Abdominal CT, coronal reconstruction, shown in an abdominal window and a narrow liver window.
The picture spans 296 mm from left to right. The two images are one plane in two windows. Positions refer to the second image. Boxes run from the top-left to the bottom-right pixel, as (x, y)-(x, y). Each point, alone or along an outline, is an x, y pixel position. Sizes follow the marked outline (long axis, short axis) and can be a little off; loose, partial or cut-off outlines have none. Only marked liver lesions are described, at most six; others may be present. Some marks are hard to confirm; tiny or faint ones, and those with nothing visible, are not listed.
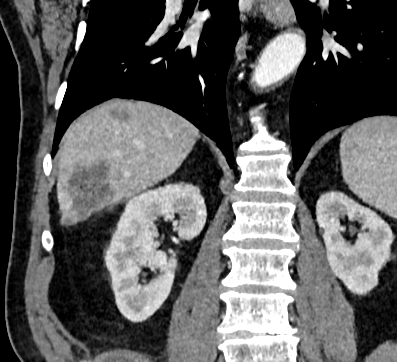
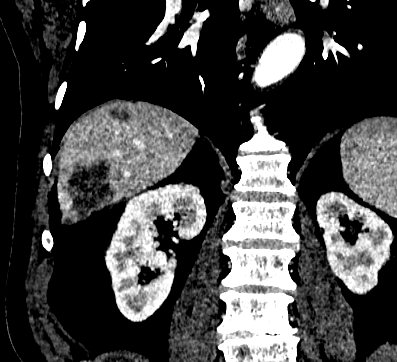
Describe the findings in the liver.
This plane shows three marked areas, which belong to two liver lesions. (1a) Hypoattenuating part, 4.5 x 3.7 cm, in the right lobe, outline (98, 161) (103, 161) (107, 165) (109, 183) (114, 190) (114, 195) (109, 203) (102, 205) (99, 208) (93, 209) (83, 216) (80, 216) (72, 208) (71, 197) (64, 188) (64, 185) (74, 166) (88, 166). (2) Hypoattenuating focal lesion in the right liver lobe, at (121, 115). This plane passes near its edge. (1b) Hypoattenuating part in the right lobe, at (68, 220).
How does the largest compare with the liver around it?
Part 1a's attenuation is about 35 HU; the adjacent liver is about 100 HU.